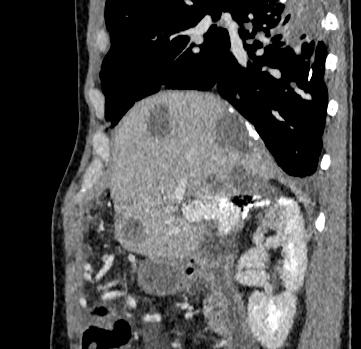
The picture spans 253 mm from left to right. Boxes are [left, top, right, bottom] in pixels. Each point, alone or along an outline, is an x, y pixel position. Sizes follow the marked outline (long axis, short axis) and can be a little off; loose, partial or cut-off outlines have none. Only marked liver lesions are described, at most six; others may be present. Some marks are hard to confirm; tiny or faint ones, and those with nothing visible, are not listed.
Portal venous CT of the liver, sagittal reformat, soft-tissue window.
{"findings": "This plane shows four marked areas, which belong to three liver lesions. (1) Oval hypoattenuating lesion, 3.3 x 2.5 cm, in the right lobe, posteriorly, subcapsular, within [214, 111, 250, 153]. (2a) Poorly enhancing, hypoattenuating part in the right lobe, posteriorly, 4.0 x 1.8 cm overall, within [206, 165, 262, 193]. (2b) Ovoid hypoattenuating part, 2.4 x 1.7 cm, in the liver, within [147, 103, 171, 137]. (3) Rounded poorly enhancing, hypoattenuating lesion, 1.8 x 1.7 cm, in the liver, within [122, 218, 143, 241].", "appearance": "Lesion 1's attenuation is about 35 HU; the adjacent liver is about 95 HU. Its margin is well defined.", "impression": "Multiple liver lesions, up to 4.0 cm here. All are hypoattenuating to the liver."}